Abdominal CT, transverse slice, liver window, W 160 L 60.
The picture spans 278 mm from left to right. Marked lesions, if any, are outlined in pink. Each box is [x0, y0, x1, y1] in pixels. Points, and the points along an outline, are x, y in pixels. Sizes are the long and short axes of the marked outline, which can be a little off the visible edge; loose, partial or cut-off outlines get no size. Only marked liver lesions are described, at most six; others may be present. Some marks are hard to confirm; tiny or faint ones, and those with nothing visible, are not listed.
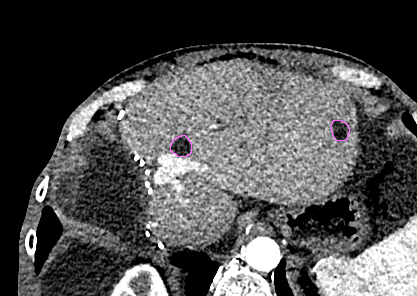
This slice shows two marked liver lesions. (1) Hypoattenuating lesion, 14 by 13 mm, in the liver, at (181, 146). (2) Hypoattenuating lesion, 14 by 11 mm, in the liver, at (340, 130). Lesion 1's attenuation is about 10 HU; the adjacent liver is about 70 HU. It is well circumscribed.